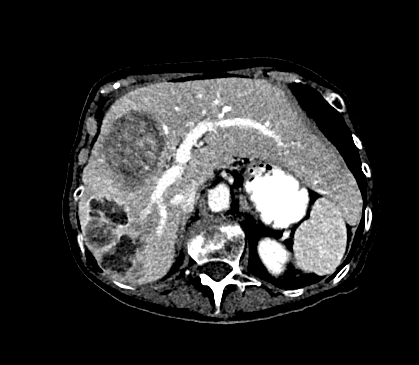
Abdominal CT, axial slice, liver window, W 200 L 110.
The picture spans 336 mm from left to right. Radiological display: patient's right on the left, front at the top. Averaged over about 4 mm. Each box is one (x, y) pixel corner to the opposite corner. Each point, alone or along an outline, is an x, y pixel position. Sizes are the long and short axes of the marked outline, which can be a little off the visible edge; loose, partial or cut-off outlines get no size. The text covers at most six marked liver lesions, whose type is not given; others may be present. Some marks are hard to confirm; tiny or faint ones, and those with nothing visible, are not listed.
This slice shows two marked liver lesions. (1) Ovoid hypoattenuating lesion, 65 x 49 mm, mainly in the right lobe, within (101, 111) to (163, 190). (2) Lobulated hypoattenuating lesion in the right liver lobe, 71 x 40 mm overall, within (85, 199) to (144, 282). Lesion 1's attenuation is about 90 HU; the adjacent liver is about 135 HU.